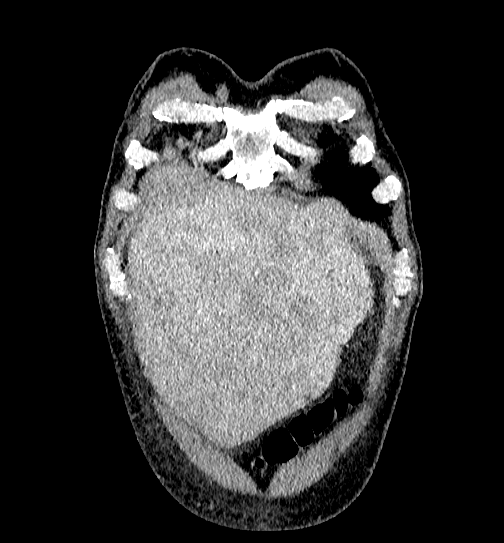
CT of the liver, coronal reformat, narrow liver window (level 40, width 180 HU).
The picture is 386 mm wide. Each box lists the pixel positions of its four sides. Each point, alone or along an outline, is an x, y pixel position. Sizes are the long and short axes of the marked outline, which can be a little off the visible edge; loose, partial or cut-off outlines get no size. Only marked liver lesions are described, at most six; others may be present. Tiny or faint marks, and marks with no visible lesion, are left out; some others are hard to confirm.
{"findings": "At least three marked liver lesions are seen on this plane. (1) Large faintly hypoattenuating lesion in the left lobe, at (283, 252). (2) Faintly hypoattenuating lesion in the left liver lobe, at (303, 307). (3) Hypoattenuating focal lesion, 5 mm, in the left lobe, outline (307, 394) (310, 394) (310, 399) (306, 399) (305, 396). Lesion 3 is too small to characterize.", "appearance": "Lesion 1 is hypoattenuating to the liver parenchyma by about 15 HU (65 versus 80 HU). It may consist of adjoining lesions.", "impression": "Multiple liver lesions in the left lobe. All are hypoattenuating to the liver."}